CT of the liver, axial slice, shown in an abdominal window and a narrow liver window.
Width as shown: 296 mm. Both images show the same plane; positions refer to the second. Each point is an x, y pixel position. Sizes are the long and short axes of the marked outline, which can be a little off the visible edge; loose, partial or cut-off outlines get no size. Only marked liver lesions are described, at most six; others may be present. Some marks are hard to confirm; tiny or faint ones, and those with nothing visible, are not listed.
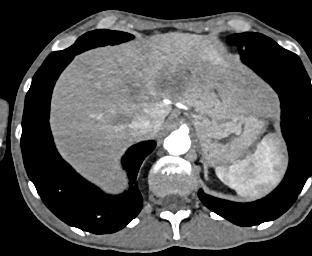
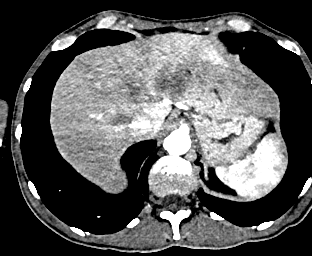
- Findings: Large hypoattenuating mass lesion in the left lobe.
- Appearance: It is hypoattenuating to the liver parenchyma by about 25 HU (70 versus 95 HU). It could be a cluster of lesions or two adjacent lesions that have merged.
- Position: (173, 80).
- Impression: Large hypoattenuating mass lesion in the left lobe.